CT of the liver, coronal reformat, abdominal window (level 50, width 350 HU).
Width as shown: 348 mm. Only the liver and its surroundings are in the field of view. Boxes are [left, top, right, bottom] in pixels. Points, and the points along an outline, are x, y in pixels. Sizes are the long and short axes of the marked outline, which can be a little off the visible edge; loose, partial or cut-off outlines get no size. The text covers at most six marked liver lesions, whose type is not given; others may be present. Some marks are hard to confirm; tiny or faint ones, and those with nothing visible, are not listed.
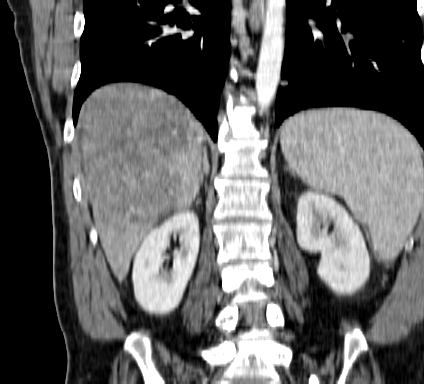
{"findings": "A large lobulated hypoattenuating lesion is seen in the right liver lobe.", "appearance": "It measures about 60 HU against about 90 HU in the liver around it. It could be a cluster of lesions or two adjacent lesions that have merged.", "position": "(127, 187).", "impression": "Large lobulated hypoattenuating lesion in the right liver lobe on this plane."}